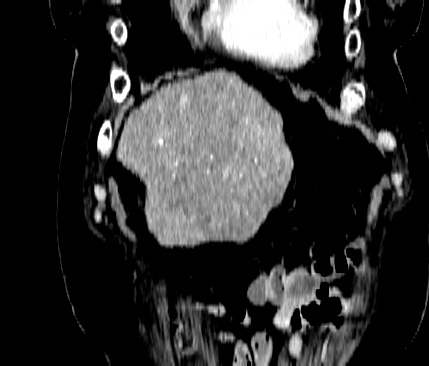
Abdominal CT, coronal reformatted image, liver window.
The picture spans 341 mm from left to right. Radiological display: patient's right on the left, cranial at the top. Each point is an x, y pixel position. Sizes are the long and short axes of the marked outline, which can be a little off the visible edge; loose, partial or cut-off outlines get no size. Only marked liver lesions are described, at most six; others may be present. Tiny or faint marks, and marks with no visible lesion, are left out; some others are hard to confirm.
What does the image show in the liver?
There is a mildly hypoattenuating lesion in the liver.
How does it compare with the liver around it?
Its attenuation is about 40 HU; the adjacent liver is about 55 HU.
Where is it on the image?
Location on the image: (203, 220).